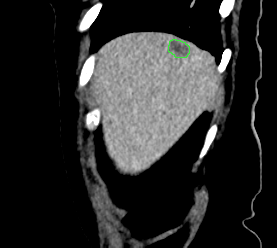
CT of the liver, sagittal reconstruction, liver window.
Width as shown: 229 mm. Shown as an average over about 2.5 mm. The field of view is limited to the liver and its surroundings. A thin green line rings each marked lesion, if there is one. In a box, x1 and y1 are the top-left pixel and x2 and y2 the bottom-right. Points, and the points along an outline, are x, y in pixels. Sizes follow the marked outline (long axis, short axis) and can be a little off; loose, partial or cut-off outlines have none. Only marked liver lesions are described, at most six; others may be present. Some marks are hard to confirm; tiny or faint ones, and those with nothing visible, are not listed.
{"findings": "There is an oval hypoattenuating lesion in the right liver lobe, measuring about 1.8 x 1.3 cm.", "appearance": "It measures about 55 HU against about 90 HU in the liver around it.", "impression": "Oval hypoattenuating lesion, 1.8 cm, in the right liver lobe."}